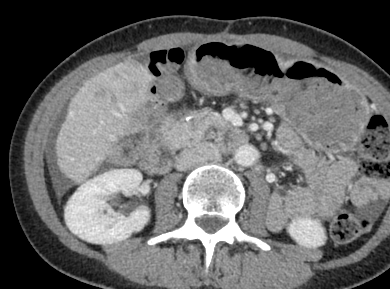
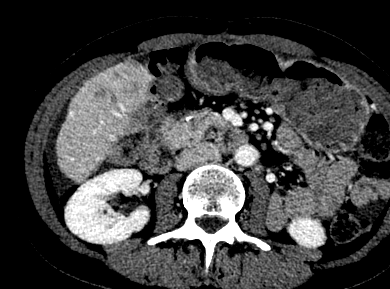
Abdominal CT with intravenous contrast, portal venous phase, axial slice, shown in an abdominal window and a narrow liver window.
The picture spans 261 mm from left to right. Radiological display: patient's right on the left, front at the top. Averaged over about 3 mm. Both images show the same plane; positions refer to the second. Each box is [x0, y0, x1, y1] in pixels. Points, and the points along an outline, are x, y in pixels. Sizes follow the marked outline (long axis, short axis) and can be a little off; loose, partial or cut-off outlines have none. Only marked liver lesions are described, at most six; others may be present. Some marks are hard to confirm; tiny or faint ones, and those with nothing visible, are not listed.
- Findings: Hypoattenuating focal lesion in the right lobe, toward the front.
- Position: (102, 93).
- Impression: Hypoattenuating focal lesion in the right lobe.